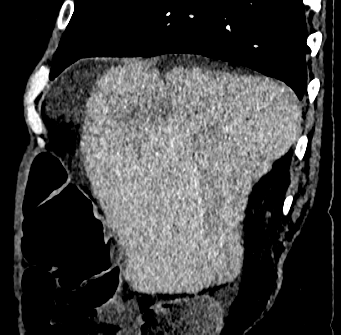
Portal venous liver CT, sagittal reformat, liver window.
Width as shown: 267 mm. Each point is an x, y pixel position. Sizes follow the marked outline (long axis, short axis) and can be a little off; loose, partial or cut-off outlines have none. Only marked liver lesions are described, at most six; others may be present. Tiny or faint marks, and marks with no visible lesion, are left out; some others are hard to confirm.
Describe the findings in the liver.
This plane shows at least two marked liver lesions. (1) Large mass with heterogeneous contrast enhancement, in the right hepatic lobe, at (132, 113). (2) Hypoattenuating lesion, in the right lobe, at (212, 214).
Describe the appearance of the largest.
Lesion 1's outline is notched, as when neighboring lesions touch.